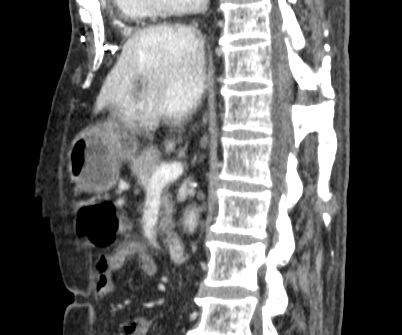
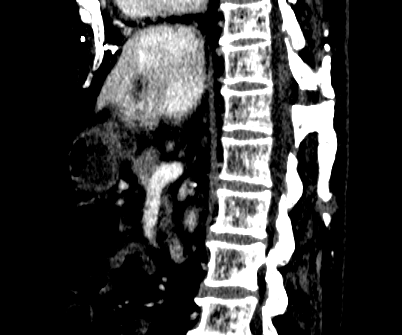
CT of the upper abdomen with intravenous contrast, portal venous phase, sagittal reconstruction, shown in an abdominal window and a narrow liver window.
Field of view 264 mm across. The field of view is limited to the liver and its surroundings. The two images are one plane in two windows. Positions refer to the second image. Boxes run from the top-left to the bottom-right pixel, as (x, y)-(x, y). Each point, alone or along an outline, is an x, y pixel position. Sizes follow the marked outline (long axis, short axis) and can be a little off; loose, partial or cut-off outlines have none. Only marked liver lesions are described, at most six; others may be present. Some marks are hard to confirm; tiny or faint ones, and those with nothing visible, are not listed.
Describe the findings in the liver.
This plane shows three marked areas that join into one lesion outside it. (1a) Hyperattenuating part in the liver, at (166, 45). (1b) Hyperattenuating part, in the liver, at (181, 91). (1c) Hypoattenuating part, in the liver, at (144, 83).
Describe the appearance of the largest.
Part 1a's attenuation is about 180 HU; the adjacent liver is about 140 HU.